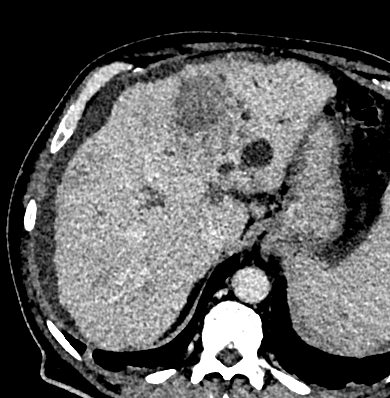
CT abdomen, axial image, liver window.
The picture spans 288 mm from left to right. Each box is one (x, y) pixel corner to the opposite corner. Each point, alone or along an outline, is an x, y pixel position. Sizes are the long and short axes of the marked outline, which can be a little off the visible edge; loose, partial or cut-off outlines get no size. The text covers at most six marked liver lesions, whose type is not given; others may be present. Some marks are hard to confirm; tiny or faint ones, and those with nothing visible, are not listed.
{"findings": "This slice shows at least two marked liver lesions. (1) Large hypoattenuating mass, in the left hepatic lobe, at (206, 115). (2) 2.5 x 2.1 cm rounded hypoattenuating lesion in the left hepatic lobe, within (241, 139) to (272, 167).", "appearance": "Lesion 1's attenuation is about 60 HU; the adjacent liver is about 80 HU.", "impression": "Multiple liver lesions in the left lobe."}